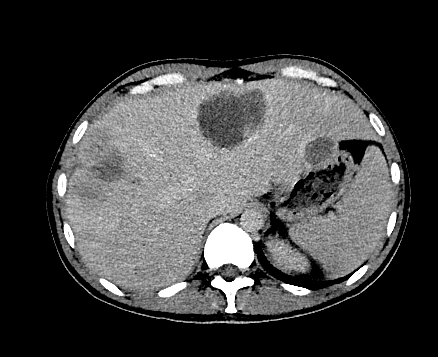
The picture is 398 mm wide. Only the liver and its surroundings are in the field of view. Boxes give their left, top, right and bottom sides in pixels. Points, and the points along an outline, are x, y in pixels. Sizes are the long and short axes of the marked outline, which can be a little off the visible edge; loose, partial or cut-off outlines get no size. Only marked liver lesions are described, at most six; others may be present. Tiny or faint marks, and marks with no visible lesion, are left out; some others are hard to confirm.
Liver CT, transverse slice, narrow liver window (level 60, width 150 HU).
This slice shows three marked liver lesions. (1) Large heterogeneous lesion in the right lobe, at (108, 160). (2) 66 x 51 mm hypoattenuating mass lesion in the left liver lobe, outline (254, 89) (259, 90) (262, 93) (265, 101) (263, 123) (261, 126) (247, 134) (239, 144) (233, 147) (227, 148) (214, 145) (203, 135) (198, 120) (198, 112) (200, 104) (209, 97) (222, 91) (241, 92) (245, 90) (253, 90). (3) Hypoattenuating lesion, 29 x 22 mm, in the left lobe, outline (318, 138) (329, 139) (333, 143) (333, 149) (332, 153) (325, 161) (320, 164) (314, 165) (309, 163) (306, 160) (305, 149) (309, 143).